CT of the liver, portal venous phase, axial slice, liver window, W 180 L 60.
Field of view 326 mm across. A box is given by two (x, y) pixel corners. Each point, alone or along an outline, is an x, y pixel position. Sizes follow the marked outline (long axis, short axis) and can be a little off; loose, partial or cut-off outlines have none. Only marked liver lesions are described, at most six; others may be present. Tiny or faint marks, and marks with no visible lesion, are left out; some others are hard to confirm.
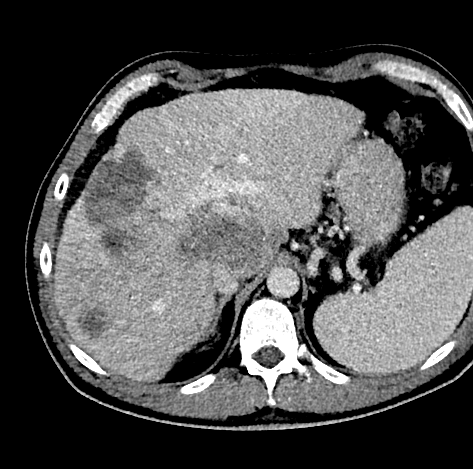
There are three marked areas on this slice; they are parts of two liver lesions. (1a) Lobulated poorly enhancing, hypoattenuating part, 75 by 41 mm overall, in the right hepatic lobe, within (84, 149)-(154, 256). (1b) Large hypoattenuating part, in the liver, at (241, 243). (2) Hypoattenuating, poorly enhancing focal lesion, in the right liver lobe, at (92, 323). This slice passes near its upper end. Part 1a's attenuation is about 45 HU; the adjacent liver is about 85 HU. It could be a cluster of lesions or two adjacent lesions that have merged.